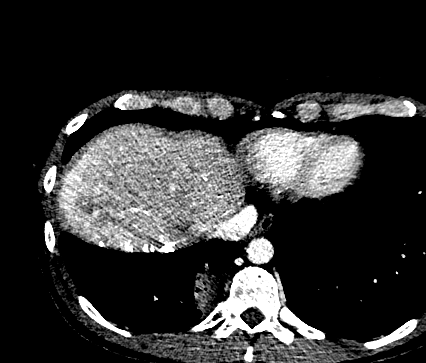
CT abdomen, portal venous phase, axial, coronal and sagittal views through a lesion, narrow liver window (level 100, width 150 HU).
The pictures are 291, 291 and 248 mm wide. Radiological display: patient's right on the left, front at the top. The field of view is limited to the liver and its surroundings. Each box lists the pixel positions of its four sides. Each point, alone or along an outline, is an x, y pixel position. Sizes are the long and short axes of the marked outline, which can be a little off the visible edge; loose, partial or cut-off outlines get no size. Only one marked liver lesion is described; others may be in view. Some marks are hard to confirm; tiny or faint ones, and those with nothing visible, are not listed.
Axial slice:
A hypoattenuating focal lesion is seen in the right lobe, toward the back. It is hypoattenuating to the liver parenchyma by about 30 HU (85 versus 115 HU). It lies at (178, 230).
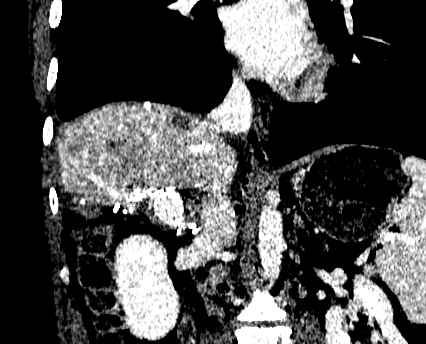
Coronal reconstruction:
18 by 14 mm. It lies within left=167, top=113, right=190, bottom=132.
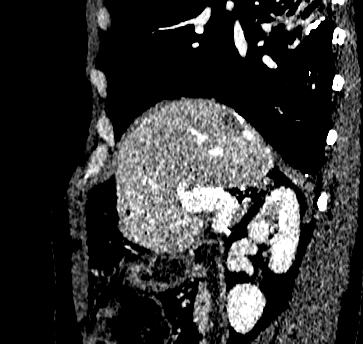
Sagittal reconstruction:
18 by 13 mm. Location on the image: left=220, top=113, right=241, bottom=134.
Impression: Hypoattenuating focal lesion in the right lobe.